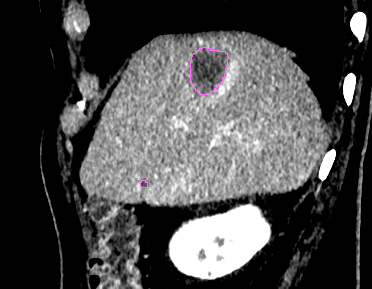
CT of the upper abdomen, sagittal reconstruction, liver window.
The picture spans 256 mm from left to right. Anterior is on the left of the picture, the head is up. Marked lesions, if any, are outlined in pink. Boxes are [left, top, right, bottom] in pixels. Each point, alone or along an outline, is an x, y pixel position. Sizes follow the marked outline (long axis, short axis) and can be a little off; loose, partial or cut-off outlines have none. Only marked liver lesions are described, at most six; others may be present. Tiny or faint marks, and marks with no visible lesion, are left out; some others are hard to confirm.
- Findings: Two marked liver lesions are seen on this plane. (1) Hypoattenuating lesion, 33 x 25 mm, in the right lobe, at (208, 67). (2) 5 mm hypoattenuating lesion in the right hepatic lobe, at (143, 184). At this size, lesion 2 is too small to characterize.
- Appearance: Lesion 1 measures about 55 HU against about 115 HU in the liver around it.
- Impression: Multiple liver lesions in the right lobe, up to 3.3 cm here.